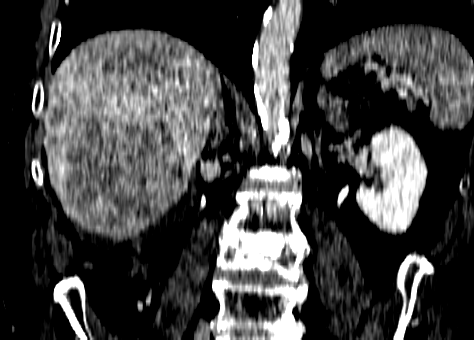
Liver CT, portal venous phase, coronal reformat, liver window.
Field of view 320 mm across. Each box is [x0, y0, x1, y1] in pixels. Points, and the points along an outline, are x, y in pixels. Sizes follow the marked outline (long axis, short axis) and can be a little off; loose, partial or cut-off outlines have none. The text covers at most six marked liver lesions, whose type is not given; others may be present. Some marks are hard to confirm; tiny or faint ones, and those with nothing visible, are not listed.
- Findings: This plane shows two marked liver lesions. (1) Large hypoattenuating mass lesion in the right liver lobe, at (119, 179). (2) 16 by 12 mm hypoattenuating focal lesion in the right liver lobe, outline 54,104 62,104 65,111 64,117 62,118 62,121 58,122 58,125 53,125 53,122 49,121 48,117 48,111 50,110 50,107 54,106.
- Appearance: Lesion 1 is hypoattenuating to the liver parenchyma by about 30 HU (95 versus 125 HU). It shows heterogeneous contrast enhancement, from about 60 to 120 HU.
- Impression: Multiple liver lesions in the right lobe.